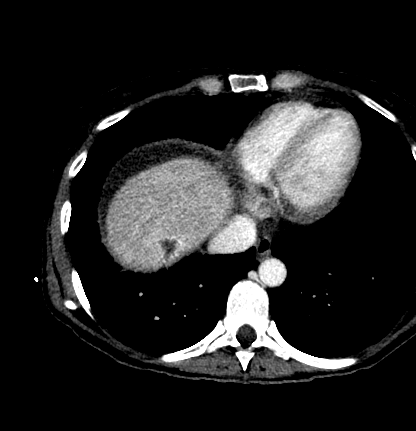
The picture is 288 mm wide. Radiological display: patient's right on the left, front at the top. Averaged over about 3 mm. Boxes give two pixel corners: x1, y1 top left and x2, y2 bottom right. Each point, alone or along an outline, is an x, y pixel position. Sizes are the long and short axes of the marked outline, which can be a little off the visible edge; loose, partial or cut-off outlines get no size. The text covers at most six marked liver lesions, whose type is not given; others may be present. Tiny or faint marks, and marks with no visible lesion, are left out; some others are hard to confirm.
Portal venous liver CT, transverse slice, liver window, W 200 L 100.
This slice shows a poorly enhancing, hypoattenuating lesion in the right liver lobe. Its attenuation is about 50 HU; the adjacent liver is about 130 HU. Its margin is well defined. It lies at (168, 246).